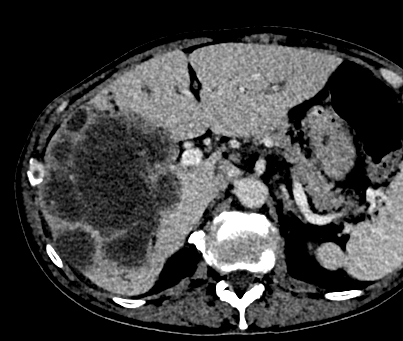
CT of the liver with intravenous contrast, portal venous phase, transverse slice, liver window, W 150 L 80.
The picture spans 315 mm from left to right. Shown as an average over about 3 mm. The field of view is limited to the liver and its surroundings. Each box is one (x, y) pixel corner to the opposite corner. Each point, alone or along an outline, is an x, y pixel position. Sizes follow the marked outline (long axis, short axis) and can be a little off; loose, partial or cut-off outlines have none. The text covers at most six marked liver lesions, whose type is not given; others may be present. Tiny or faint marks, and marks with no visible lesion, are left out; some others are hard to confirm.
On this image: Two focal liver lesions are marked on this slice. (1) 135 x 114 mm hypoattenuating, poorly enhancing mass mostly in the right hepatic lobe, within (37, 108) to (180, 270). (2) Hypoattenuating lesion in the liver, at (146, 89). This slice passes near its lower end. Lesion 1 is hypoattenuating to the liver parenchyma by about 55 HU (35 versus 90 HU).
IMPRESSION: Two liver lesions, the largest 13.5 cm on this slice.